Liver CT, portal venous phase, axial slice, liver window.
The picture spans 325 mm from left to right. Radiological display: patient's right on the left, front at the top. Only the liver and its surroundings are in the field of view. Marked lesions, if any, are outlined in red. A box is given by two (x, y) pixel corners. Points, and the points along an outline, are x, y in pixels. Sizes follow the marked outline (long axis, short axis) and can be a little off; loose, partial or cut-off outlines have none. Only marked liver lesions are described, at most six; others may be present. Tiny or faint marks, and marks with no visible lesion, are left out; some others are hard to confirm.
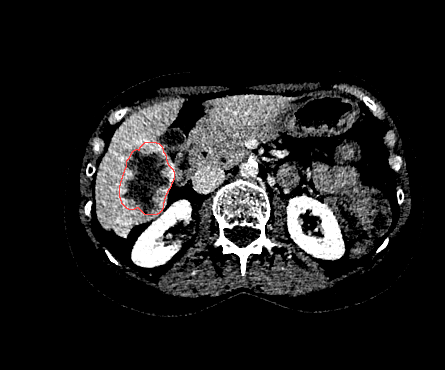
FINDINGS: Hypoattenuating lesion in the right liver lobe, about 5.2 x 3.9 cm. Its attenuation is about 50 HU; the adjacent liver is about 120 HU. It is partially enhancing.
Conclusion: Hypoattenuating lesion in the right liver lobe, up to 5.2 cm here.